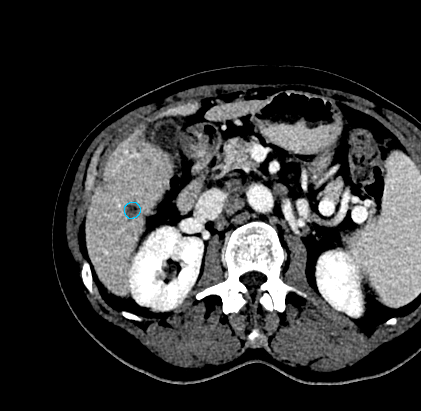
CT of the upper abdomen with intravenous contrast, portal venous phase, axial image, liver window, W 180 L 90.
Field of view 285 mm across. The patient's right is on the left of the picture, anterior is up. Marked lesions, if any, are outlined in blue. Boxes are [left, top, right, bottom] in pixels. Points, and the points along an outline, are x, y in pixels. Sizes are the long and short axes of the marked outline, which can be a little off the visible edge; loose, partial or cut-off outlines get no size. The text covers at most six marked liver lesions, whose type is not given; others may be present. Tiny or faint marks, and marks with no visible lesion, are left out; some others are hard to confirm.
On this image: Hypoattenuating, poorly enhancing lesion in the right hepatic lobe, about 11 by 10 mm. Its attenuation is about 45 HU; the adjacent liver is about 110 HU.
Impression: Hypoattenuating, poorly enhancing lesion, 1.1 cm, in the right hepatic lobe.